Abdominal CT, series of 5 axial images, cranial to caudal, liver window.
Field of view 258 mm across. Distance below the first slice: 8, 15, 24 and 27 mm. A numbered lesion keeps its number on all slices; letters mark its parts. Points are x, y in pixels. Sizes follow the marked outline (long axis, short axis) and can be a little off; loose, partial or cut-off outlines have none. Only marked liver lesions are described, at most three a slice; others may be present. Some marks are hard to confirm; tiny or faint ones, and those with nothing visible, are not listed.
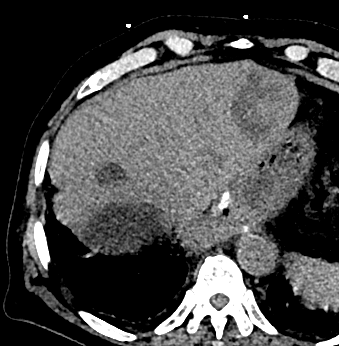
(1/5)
This slice shows three marked liver lesions. (1) Ovoid lesion, 63 by 39 mm, in the right liver lobe, at (117, 227). (2) Mass lesion in the left liver lobe, at (244, 108). (3) Lesion, 25 by 19 mm, in the right hepatic lobe, at (106, 174).
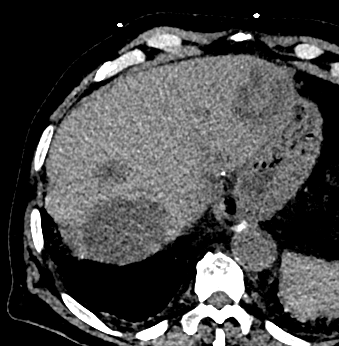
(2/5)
This slice shows at least four marked liver lesions. (1) Oval focal lesion, 68 by 50 mm, in the right hepatic lobe, subcapsular, at (121, 230). (2) Round focal lesion, 48 by 40 mm, in the left lobe, at (264, 95). (3) 22 by 17 mm oval lesion in the right lobe, at (112, 171).
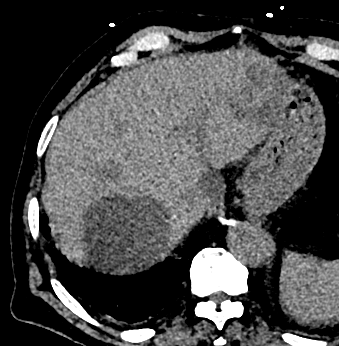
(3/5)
This slice shows at least four marked liver lesions. (1) Lesion, 71 by 64 mm, in the right liver lobe, subcapsular, at (121, 234). (2) Lobulated lesion in the left lobe, at (278, 87). (4) Round lesion, 20 by 17 mm, in the liver, abutting the liver capsule, at (211, 182).
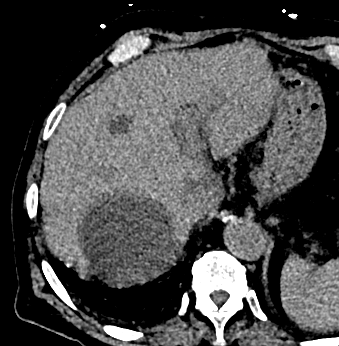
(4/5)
Three marked liver lesions are seen on this slice. (1) Rounded lesion, 77 by 71 mm, mostly in the right hepatic lobe, subcapsular, at (124, 238). (5) Oval focal lesion, 20 by 15 mm, in the liver, at (120, 125). (4) Lesion, in the liver, at (209, 180).
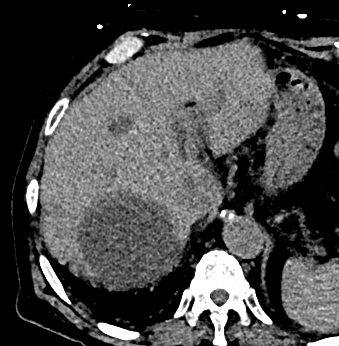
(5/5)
This slice shows at least two marked liver lesions. (1) Rounded lesion, 79 by 72 mm, in the right hepatic lobe, subcapsular, at (125, 240). (5) Oval focal lesion, 20 by 14 mm, in the liver, at (121, 125).
Summary: These slices show five marked liver lesions in both lobes. The largest has a longest axial diameter of 79 mm over all slices, spans 86 mm from top to bottom and holds about 210 mL.